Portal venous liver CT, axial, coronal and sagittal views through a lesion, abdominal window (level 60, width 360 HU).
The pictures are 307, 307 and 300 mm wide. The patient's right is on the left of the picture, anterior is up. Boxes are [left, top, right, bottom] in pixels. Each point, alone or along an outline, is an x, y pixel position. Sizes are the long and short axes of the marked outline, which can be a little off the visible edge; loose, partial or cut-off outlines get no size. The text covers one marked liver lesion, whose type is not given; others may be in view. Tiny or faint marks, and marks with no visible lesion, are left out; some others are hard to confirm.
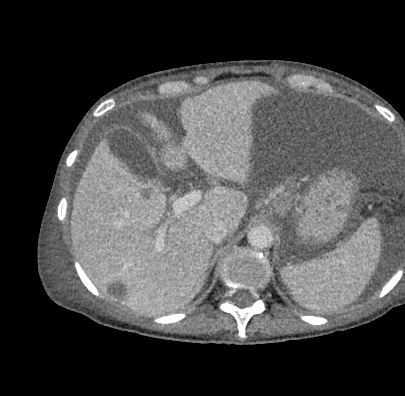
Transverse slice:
This slice shows a round poorly enhancing, hypoattenuating lesion in the right hepatic lobe, posteriorly, about 16 by 14 mm. It is hypoattenuating to the liver parenchyma by about 75 HU (40 versus 115 HU). Its bounding box is [107, 281, 126, 299].
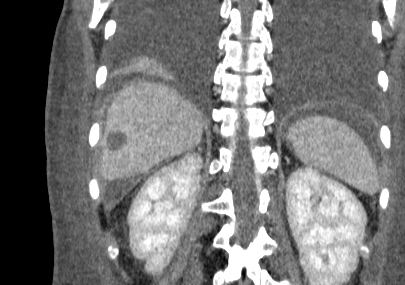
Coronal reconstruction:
16 by 15 mm. It lies within [107, 131, 126, 149].
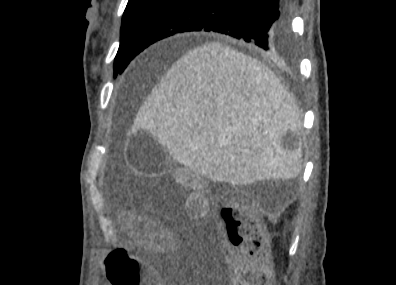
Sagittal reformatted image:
16 by 15 mm. It lies within [281, 131, 298, 149].
Summary: The lesion spans 15 mm transverse, 14 mm anteroposterior and 15 mm craniocaudal, volume about 1.8 mL.